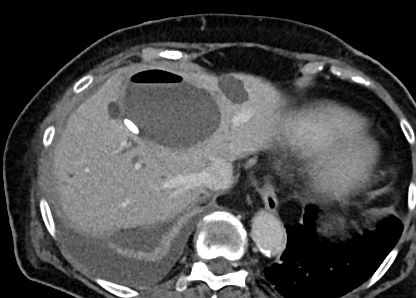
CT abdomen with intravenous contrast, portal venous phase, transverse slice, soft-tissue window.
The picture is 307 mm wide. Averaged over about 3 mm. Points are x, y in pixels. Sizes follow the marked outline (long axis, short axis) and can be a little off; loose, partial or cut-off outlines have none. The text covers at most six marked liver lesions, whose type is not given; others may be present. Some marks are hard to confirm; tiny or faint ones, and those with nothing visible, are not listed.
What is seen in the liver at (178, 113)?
Hypoattenuating focal lesion in the liver, about 84 x 53 mm. It measures about 20 HU against about 85 HU in the liver around it. It is heterogeneous. It is well defined.
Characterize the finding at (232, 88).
Hypoattenuating focal lesion in the left liver lobe, about 25 x 17 mm. It is hypoattenuating to the liver parenchyma by about 80 HU (15 versus 95 HU). Its margin is well defined.
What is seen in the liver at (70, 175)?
Hypoattenuating lesion in the right hepatic lobe, about 3 mm. At this size it is too small to characterize.